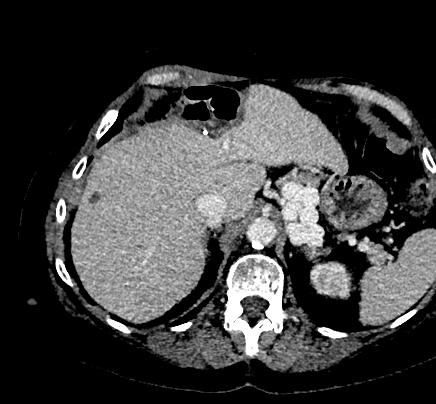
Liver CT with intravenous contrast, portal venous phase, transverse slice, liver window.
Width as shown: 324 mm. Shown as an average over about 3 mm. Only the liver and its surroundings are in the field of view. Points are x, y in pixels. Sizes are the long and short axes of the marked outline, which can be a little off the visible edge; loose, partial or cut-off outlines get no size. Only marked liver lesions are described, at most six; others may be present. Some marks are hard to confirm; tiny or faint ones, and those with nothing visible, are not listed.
A hypoattenuating lesion is seen in the right liver lobe; it measures about 0.9 cm on this slice. At this size it is too small to characterize. It lies at (95, 197).